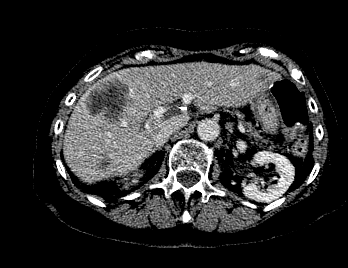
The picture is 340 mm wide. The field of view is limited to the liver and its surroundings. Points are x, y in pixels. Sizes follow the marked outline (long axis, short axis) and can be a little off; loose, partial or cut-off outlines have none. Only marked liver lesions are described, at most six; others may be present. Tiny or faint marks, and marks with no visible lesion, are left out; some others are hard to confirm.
Portal venous liver CT, axial image, liver window, W 180 L 80.
- Findings: Three marked liver lesions are seen on this slice. (1) Rounded hypoattenuating, poorly enhancing lesion, 4.5 x 4.2 cm, mostly in the right hepatic lobe, at (110, 99). (2) Round hypoattenuating focal lesion, 1.2 x 1.1 cm, in the left hepatic lobe, at (263, 79). (3) Poorly enhancing, hypoattenuating lesion, in the right lobe, at (104, 162). This slice passes near its upper end.
- Appearance: Lesion 1 measures about 45 HU against about 90 HU in the liver around it.
- Impression: Three liver lesions in both lobes, the largest 4.5 cm on this slice. All are hypoattenuating to the liver.